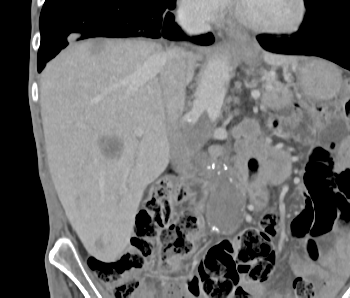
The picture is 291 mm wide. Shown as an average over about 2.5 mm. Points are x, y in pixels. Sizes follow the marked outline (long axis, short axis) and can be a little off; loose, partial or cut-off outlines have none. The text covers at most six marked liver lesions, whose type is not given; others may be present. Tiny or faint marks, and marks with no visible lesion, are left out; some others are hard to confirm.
CT of the liver, coronal reformat, soft-tissue window.
Findings: This plane shows at least three marked liver lesions. (1) Hypoattenuating lesion, 2.4 x 2.0 cm, in the right lobe, at (111, 146). (2) Oval hypoattenuating lesion, 1.6 x 1.2 cm, in the right lobe, subcapsular, at (97, 46). (3) Round hypoattenuating focal lesion, in the right hepatic lobe, at (99, 244). This plane passes near its edge. Lesion 1's attenuation is about 50 HU; the adjacent liver is about 100 HU.
Conclusion: Multiple liver lesions in the right lobe, up to 2.4 cm here. All are hypoattenuating to the liver.